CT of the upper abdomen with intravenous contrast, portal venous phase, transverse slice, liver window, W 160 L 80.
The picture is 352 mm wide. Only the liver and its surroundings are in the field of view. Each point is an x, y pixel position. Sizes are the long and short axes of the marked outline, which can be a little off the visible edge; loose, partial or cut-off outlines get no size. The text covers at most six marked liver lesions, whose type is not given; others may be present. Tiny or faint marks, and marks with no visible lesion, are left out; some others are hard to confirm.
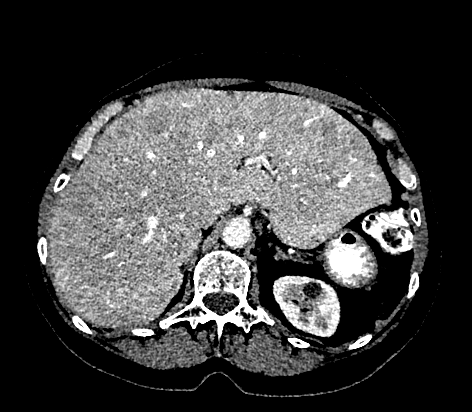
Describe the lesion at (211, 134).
Mildly hypoattenuating focal lesion in the left lobe. It is hypoattenuating to the liver parenchyma by about 15 HU (90 versus 105 HU).
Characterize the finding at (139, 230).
Hypoattenuating lesion in the right liver lobe. Its attenuation is about 80 HU; the adjacent liver is about 100 HU.
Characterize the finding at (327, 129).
Rounded hypoattenuating lesion in the left hepatic lobe, about 1.4 x 1.3 cm. It measures about 85 HU against about 105 HU in the liver around it.